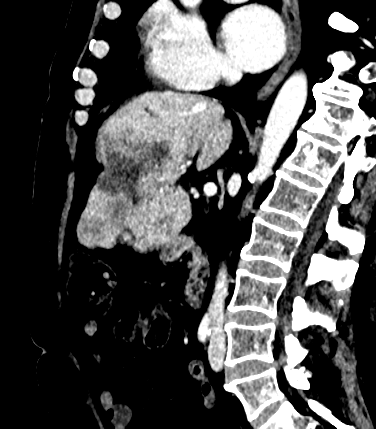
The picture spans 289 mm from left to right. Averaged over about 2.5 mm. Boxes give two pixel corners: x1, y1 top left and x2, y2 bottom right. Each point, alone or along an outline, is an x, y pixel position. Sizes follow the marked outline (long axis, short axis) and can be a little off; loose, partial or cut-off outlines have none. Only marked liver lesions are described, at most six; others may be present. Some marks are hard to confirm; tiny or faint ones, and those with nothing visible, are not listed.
Abdominal CT with intravenous contrast, portal venous phase, sagittal reformatted image, liver window.
This plane shows a large hypoattenuating mass in the left liver lobe. It is hypoattenuating to the liver parenchyma by about 35 HU (60 versus 95 HU). It enhances only in part, measuring from about 25 to 95 HU. It could be a cluster of lesions or two adjacent lesions that have merged. Position: (127, 158).